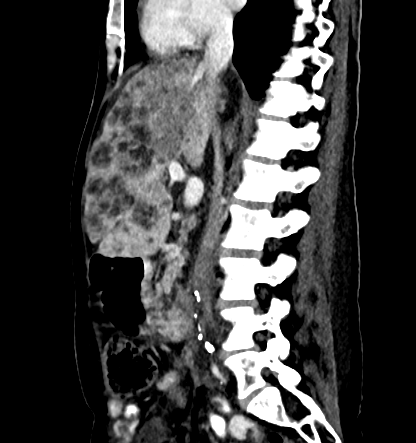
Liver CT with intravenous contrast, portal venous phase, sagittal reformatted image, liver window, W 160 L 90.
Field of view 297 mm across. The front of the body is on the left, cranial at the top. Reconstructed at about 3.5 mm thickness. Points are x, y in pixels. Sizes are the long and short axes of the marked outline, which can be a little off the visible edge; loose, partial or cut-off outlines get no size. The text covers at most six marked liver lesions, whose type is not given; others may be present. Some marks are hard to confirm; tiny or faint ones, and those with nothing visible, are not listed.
Findings: One marked liver lesion appears as at least two separate parts on this plane. (1a) Large hypoattenuating part mainly in the left lobe, at (127, 151). (1b) 7 mm hypoattenuating part in the left lobe, at (139, 84). Part 1a is hypoattenuating to the liver parenchyma by about 30 HU (65 versus 95 HU). It enhances unevenly, from about 40 to 100 HU. It may consist of adjoining lesions.